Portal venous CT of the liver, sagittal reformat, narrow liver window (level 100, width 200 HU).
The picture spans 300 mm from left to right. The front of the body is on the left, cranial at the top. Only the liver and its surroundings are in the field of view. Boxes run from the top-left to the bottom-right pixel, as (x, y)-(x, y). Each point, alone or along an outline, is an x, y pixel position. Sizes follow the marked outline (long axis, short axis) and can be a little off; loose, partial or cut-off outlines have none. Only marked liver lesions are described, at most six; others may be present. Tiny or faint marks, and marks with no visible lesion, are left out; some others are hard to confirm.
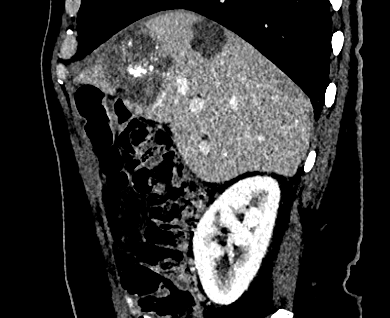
{"findings": "Two focal liver lesions are marked on this plane. (1) Rounded hypoattenuating lesion, 65 x 56 mm, mainly in the right lobe, subcapsular, outline (137, 22) (145, 23) (155, 35) (159, 43) (160, 49) (172, 59) (172, 65) (167, 69) (164, 74) (165, 80) (163, 89) (148, 105) (139, 105) (132, 103) (119, 95) (112, 87) (107, 85) (102, 80) (98, 58) (99, 52) (103, 47) (122, 31). (2) Poorly enhancing, hypoattenuating mass, 31 x 28 mm, in the right hepatic lobe, abutting the liver capsule, outline (201, 19) (207, 19) (216, 23) (224, 30) (225, 33) (225, 40) (221, 49) (212, 57) (202, 56) (198, 51) (194, 50) (191, 45) (191, 41) (193, 38) (193, 25) (195, 22).", "appearance": "Lesion 1's attenuation is about 70 HU; the adjacent liver is about 115 HU. It enhances unevenly, from about 40 to 140 HU.", "impression": "Two liver lesions in the right lobe, the largest 6.5 cm on this plane."}